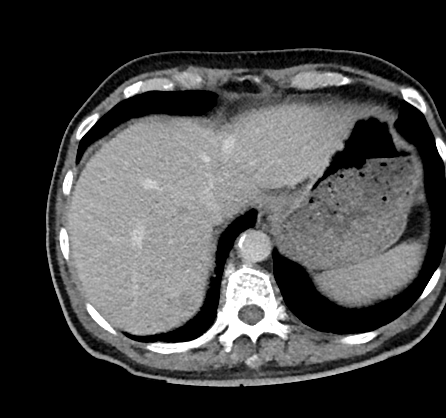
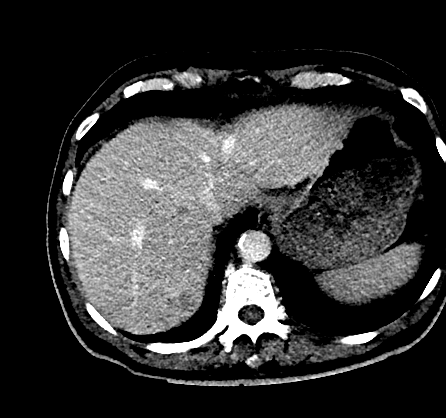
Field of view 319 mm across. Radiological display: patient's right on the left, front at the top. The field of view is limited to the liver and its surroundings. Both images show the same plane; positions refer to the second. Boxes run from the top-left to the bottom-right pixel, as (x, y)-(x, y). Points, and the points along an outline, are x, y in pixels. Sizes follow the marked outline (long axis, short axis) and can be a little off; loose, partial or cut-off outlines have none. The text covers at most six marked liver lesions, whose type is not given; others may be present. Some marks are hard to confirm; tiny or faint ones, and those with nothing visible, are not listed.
Abdominal CT, portal venous phase, axial slice, soft-tissue window, then liver window.
This slice shows two marked liver lesions. (1) 12 x 10 mm mildly hypoattenuating lesion in the right liver lobe, toward the back, outline (183, 292) (189, 292) (194, 296) (194, 302) (192, 304) (186, 305) (179, 301) (179, 296). (2) 6 x 4 mm hypoattenuating lesion in the right liver lobe, within (179, 208)-(186, 213). At this size, lesion 2 is too small to characterize. Lesion 1's attenuation is about 75 HU; the adjacent liver is about 90 HU.